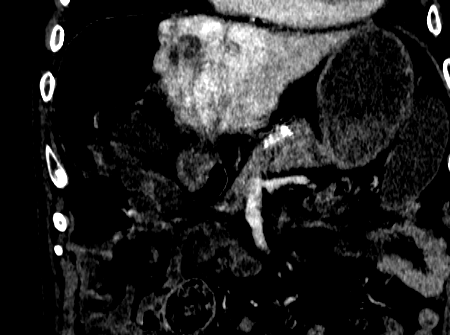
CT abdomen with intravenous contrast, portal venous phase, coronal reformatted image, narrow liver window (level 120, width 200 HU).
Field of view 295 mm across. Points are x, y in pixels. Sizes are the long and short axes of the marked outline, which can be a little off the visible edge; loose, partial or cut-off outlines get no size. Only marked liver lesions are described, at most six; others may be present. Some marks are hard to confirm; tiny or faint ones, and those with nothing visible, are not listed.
On this image: Large lobulated lesion with heterogeneous contrast enhancement in the liver. It ranges from about 65 to 205 HU. It may consist of adjoining lesions. Location on the image: (214, 66).
Conclusion: Large lobulated lesion with heterogeneous contrast enhancement in the liver on this plane.